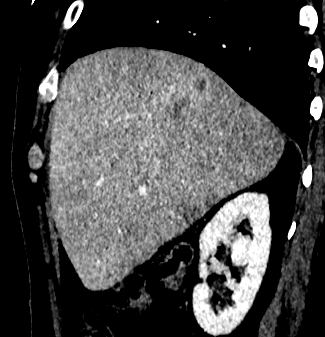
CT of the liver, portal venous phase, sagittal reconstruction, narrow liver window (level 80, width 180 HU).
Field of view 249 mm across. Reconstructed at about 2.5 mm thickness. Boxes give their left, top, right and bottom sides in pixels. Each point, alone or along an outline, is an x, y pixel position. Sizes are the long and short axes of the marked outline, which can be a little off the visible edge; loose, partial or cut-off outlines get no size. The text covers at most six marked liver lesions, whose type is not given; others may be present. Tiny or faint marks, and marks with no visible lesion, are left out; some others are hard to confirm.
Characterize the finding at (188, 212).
Hypoattenuating lesion in the right hepatic lobe. This plane passes near its edge. Its attenuation is about 55 HU; the adjacent liver is about 85 HU.
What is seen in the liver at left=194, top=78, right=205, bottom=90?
Rounded poorly enhancing, hypoattenuating lesion in the right liver lobe, about 10 x 9 mm. It measures about 50 HU against about 90 HU in the liver around it.
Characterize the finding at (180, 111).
Hypoattenuating lesion in the right liver lobe. Its attenuation is about 70 HU; the adjacent liver is about 95 HU.